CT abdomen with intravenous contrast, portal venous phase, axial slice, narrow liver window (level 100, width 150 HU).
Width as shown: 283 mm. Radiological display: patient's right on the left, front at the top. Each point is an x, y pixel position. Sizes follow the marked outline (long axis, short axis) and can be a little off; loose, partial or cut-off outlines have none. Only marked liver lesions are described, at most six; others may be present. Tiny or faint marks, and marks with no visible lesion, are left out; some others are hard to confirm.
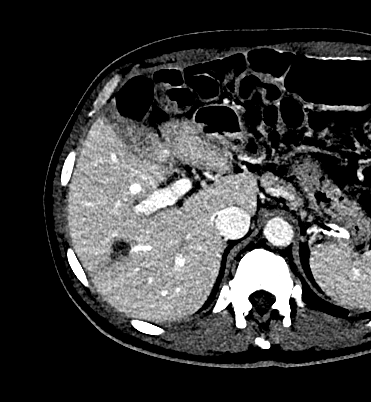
Two marked liver lesions are seen on this slice. (1) Hypoattenuating mass lesion, in the right hepatic lobe, anteriorly, at (141, 145). This slice passes near its lower end. (2) Hypoattenuating, poorly enhancing focal lesion, 19 x 15 mm, in the right hepatic lobe, at (120, 250). Lesion 1 measures about 95 HU against about 120 HU in the liver around it.